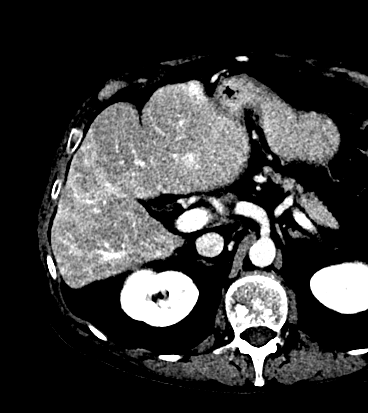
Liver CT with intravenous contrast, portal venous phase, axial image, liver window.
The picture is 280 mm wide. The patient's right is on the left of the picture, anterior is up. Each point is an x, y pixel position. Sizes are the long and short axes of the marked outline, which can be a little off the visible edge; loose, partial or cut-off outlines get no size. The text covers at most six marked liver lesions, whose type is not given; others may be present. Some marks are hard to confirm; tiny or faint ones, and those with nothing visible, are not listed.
Findings: Two focal liver lesions are marked on this slice. (1) 7 mm hyperattenuating lesion in the liver, at (189, 159). (2) Hyperattenuating focal lesion, in the left hepatic lobe, abutting the liver capsule, at (193, 85). It is larger on the slices above. Lesion 1 is too small to characterize.
Impression: Two liver lesions on this slice.